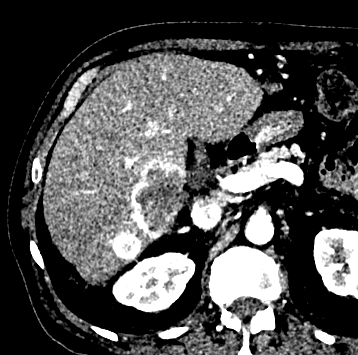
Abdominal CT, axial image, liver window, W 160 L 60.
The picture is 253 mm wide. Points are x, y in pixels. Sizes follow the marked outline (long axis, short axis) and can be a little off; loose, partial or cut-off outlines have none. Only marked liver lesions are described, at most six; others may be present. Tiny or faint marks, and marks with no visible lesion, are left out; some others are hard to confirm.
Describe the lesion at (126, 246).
Hyperattenuating lesion in the right hepatic lobe, posteriorly. It measures about 145 HU against about 75 HU in the liver around it.
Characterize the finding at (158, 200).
Hypoattenuating lesion mostly in the right hepatic lobe. It is larger on the slices above. It is hypoattenuating to the liver parenchyma by about 40 HU (55 versus 95 HU). It is heterogeneous, ranging from about 25 to 85 HU.
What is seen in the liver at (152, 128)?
Round hyperattenuating lesion in the liver, about 10 by 9 mm. It is hyperattenuating to the liver parenchyma by about 50 HU (120 versus 70 HU).